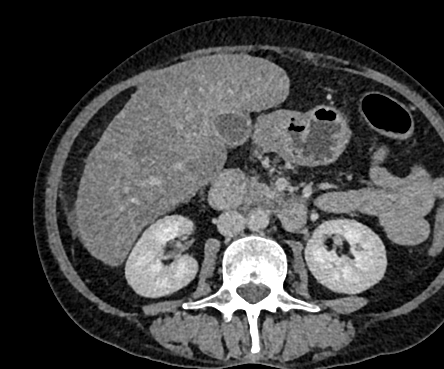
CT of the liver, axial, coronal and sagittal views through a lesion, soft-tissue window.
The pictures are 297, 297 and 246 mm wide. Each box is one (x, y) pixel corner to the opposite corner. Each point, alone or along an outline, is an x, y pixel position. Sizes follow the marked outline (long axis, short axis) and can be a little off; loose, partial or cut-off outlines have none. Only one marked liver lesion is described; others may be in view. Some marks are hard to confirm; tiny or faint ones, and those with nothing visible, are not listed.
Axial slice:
Faintly hypoattenuating focal lesion in the liver. It is hypoattenuating to the liver parenchyma by about 15 HU (40 versus 55 HU). Location on the image: (206, 164).
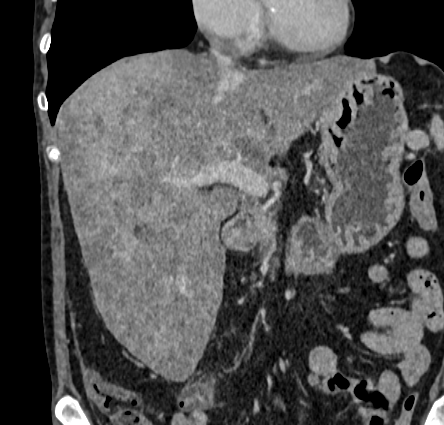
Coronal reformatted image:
It lies at (208, 262).
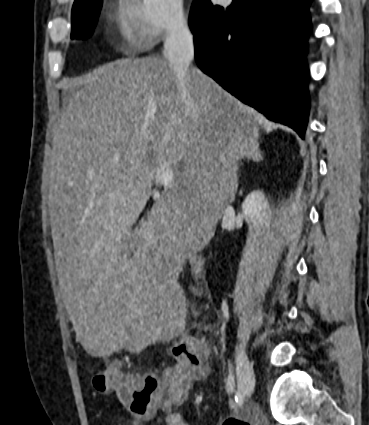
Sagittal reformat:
Location on the image: (162, 263).
IMPRESSION: Faintly hypoattenuating focal lesion in the liver.